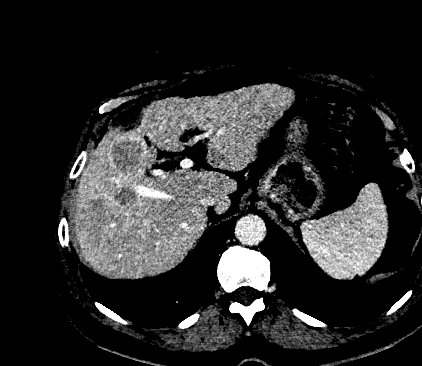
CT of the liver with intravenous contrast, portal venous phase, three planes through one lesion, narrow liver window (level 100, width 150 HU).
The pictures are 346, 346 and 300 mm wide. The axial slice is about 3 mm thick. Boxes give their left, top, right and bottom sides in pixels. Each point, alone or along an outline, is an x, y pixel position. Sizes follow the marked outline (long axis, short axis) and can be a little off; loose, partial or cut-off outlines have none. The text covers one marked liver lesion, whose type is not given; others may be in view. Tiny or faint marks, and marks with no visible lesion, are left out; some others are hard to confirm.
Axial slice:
A rounded hypoattenuating focal lesion is seen in the liver; it measures about 26 by 26 mm on this slice. It is hypoattenuating to the liver parenchyma by about 25 HU (90 versus 115 HU). Outline: (123, 141) (136, 142) (139, 144) (141, 148) (139, 161) (135, 168) (131, 171) (124, 171) (120, 169) (113, 160) (112, 155) (113, 146).
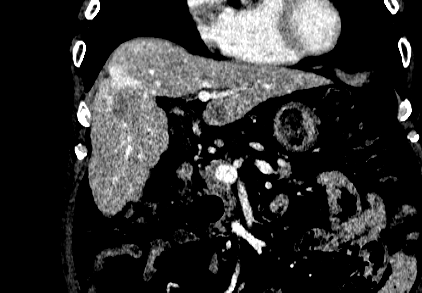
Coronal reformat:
27 by 25 mm. Its edge follows (123, 88) (129, 88) (135, 90) (140, 96) (139, 112) (133, 118) (118, 117) (114, 114) (112, 110) (114, 96) (118, 90).
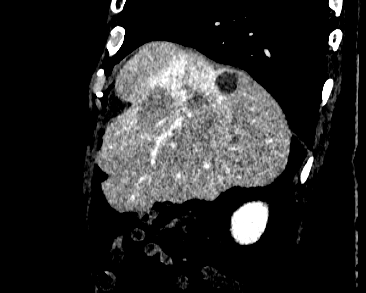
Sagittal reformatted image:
32 by 22 mm. Its outline runs through (157, 87) (164, 89) (170, 96) (172, 100) (170, 109) (167, 112) (167, 114) (163, 116) (154, 118) (153, 120) (142, 121) (139, 116) (141, 104) (150, 91).
Conclusion: The lesion spans 25 mm transverse, 28 mm anteroposterior and 29 mm craniocaudal, volume about 9 mL.